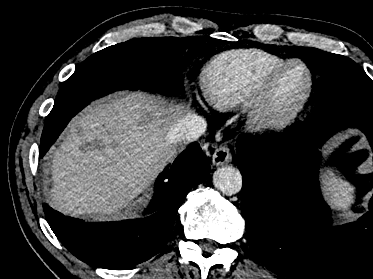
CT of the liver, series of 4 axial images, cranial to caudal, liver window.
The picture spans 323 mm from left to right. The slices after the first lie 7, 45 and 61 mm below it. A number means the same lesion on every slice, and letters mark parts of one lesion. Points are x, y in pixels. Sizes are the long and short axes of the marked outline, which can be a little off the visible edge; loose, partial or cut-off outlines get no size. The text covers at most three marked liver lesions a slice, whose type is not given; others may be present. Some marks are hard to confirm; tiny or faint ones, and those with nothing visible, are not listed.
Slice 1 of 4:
At least two marked liver lesions are seen on this slice. (1) Hypoattenuating lesion, 21 by 9 mm, in the right lobe, at (96, 144). (2) Faintly hypoattenuating focal lesion, in the liver, at (147, 117). Lesion 1 measures about 60 HU against about 85 HU in the liver around it.
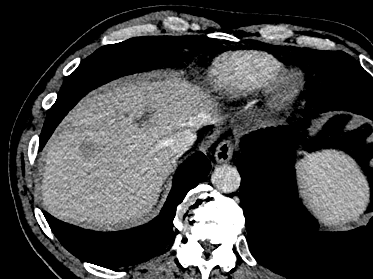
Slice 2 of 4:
Two marked liver lesions are seen on this slice. (2) 20 by 12 mm hypoattenuating focal lesion in the liver, at (143, 120). (1) 13 by 12 mm hypoattenuating lesion in the right liver lobe, at (86, 149). Lesion 2's attenuation is about 45 HU; the adjacent liver is about 85 HU.
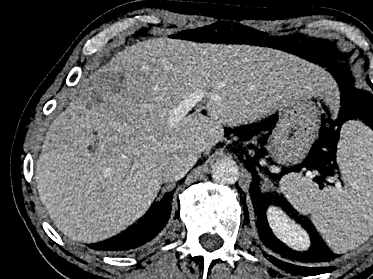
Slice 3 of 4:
Two marked liver lesions are seen on this slice. (3) Slightly hypoattenuating mass mainly in the right lobe, at (94, 92). (4) Hypoattenuating lesion in the right liver lobe, at (92, 148). Lesion 3's attenuation is about 65 HU; the adjacent liver is about 75 HU.
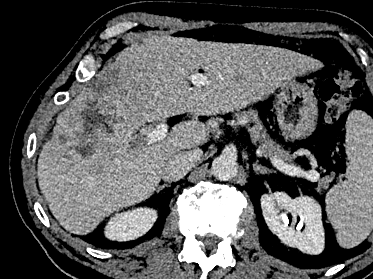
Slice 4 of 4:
This slice shows at least two marked liver lesions. (3) Large hypoattenuating lesion, in the right hepatic lobe, at (96, 118). (5) 17 by 14 mm hypoattenuating focal lesion in the right liver lobe, at (139, 140). Lesion 3 measures about 55 HU against about 80 HU in the liver around it. Its outline is notched, as when neighboring lesions touch.
Conclusion: These slices show five marked liver lesions.